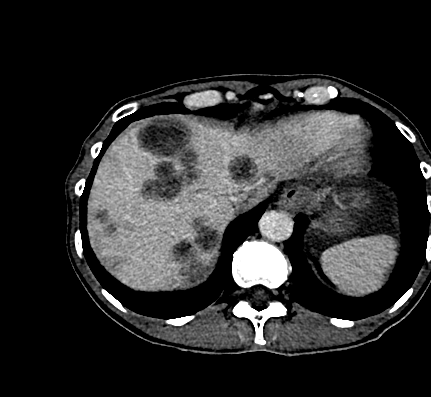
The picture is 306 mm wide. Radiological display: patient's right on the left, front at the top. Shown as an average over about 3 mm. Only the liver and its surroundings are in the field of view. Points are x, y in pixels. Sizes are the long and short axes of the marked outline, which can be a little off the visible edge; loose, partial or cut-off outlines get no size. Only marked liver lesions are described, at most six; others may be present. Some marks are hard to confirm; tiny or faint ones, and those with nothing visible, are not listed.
CT of the upper abdomen with intravenous contrast, portal venous phase, axial slice, narrow liver window (level 80, width 150 HU).
- Findings: Four marked liver lesions are seen on this slice. (1) Lobulated hypoattenuating, poorly enhancing lesion in the liver, 61 by 47 mm overall, at (170, 139). (2) Hypoattenuating, poorly enhancing lesion mostly in the right hepatic lobe, subcapsular, 46 by 27 mm overall, at (187, 254). (3) Round hypoattenuating, poorly enhancing focal lesion, 21 by 20 mm, in the liver, at (243, 169). (4) Poorly enhancing, hypoattenuating lesion, in the right liver lobe, at (102, 216). This slice passes near its upper end.
- Appearance: Lesion 1 measures about 45 HU against about 95 HU in the liver around it. It could be a cluster of lesions or two adjacent lesions that have merged.
- Impression: Four liver lesions, the largest 6.1 cm on this slice. All are hypoattenuating to the liver.